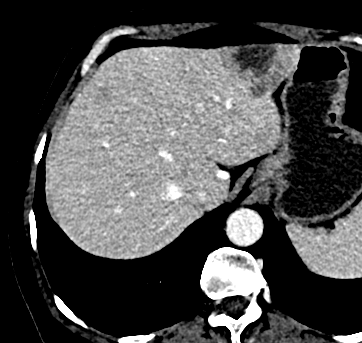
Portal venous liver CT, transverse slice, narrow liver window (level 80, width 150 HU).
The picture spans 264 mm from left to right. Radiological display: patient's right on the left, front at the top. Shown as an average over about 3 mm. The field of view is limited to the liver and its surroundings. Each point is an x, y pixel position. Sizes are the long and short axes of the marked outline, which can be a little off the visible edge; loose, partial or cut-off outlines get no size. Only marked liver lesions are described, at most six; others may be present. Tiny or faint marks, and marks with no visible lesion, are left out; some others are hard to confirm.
This slice shows a rounded hypoattenuating lesion in the left liver lobe, subcapsular, about 4.1 x 3.4 cm. Its attenuation is about 55 HU; the adjacent liver is about 100 HU. It enhances only in part, measuring from about 20 to 90 HU.